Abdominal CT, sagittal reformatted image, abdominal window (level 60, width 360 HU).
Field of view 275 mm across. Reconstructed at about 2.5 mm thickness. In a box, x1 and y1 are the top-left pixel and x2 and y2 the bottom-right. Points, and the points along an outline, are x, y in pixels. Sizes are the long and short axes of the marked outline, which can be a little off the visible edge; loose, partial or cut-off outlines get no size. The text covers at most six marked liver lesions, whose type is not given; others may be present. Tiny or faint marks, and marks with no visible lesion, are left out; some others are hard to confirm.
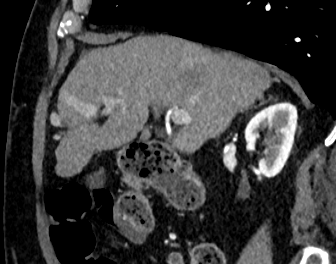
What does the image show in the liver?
A hypoattenuating lesion is seen in the right liver lobe.
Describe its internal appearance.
It is hypoattenuating to the liver parenchyma by about 20 HU (40 versus 60 HU).
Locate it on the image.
Location on the image: (187, 76).